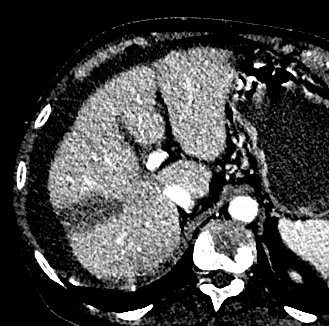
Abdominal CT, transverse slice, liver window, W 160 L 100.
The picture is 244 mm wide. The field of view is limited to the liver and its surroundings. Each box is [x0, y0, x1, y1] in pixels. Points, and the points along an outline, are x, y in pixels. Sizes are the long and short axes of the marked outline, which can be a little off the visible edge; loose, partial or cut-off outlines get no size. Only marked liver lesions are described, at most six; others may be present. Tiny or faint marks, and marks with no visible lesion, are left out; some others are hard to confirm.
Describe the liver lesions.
There is a hypoattenuating lesion in the right hepatic lobe, measuring about 50 x 26 mm.
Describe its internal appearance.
It measures about 70 HU against about 125 HU in the liver around it.
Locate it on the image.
Outline: 91,193 99,193 104,196 120,199 123,202 122,212 118,216 113,217 105,223 98,225 91,230 80,232 67,231 58,217 57,211 66,205 77,202.